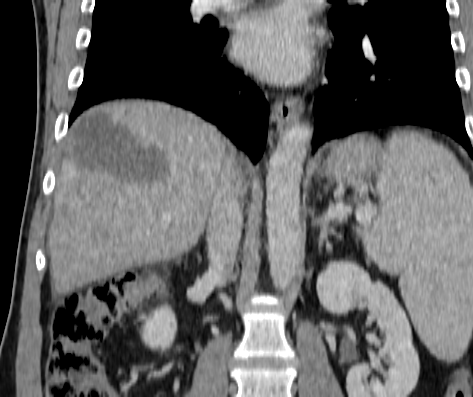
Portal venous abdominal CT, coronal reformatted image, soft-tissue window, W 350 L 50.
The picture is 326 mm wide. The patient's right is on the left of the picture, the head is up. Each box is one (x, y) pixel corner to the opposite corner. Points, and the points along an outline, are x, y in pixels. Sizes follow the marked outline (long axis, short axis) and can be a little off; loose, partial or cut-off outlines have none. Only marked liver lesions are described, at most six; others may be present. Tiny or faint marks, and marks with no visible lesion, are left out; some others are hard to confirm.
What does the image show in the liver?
This plane shows a hypoattenuating mass in the right lobe, about 72 x 43 mm overall.
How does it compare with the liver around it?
Its attenuation is about 30 HU; the adjacent liver is about 80 HU. It could be a cluster of lesions or two adjacent lesions that have merged.
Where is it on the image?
Position: (66, 110) to (168, 185).